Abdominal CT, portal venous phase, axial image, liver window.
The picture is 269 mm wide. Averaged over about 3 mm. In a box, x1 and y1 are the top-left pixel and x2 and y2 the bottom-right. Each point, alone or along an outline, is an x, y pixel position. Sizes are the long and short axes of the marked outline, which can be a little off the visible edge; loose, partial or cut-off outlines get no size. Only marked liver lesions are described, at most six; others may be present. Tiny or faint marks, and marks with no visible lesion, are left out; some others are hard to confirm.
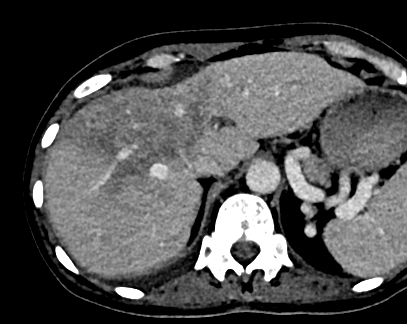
- Findings: A large slightly hypoattenuating mass is seen mainly in the right lobe.
- Appearance: Its attenuation is about 80 HU; the adjacent liver is about 95 HU.
- Position: It lies at (131, 130).
- Impression: Large slightly hypoattenuating mass mainly in the right lobe on this slice.